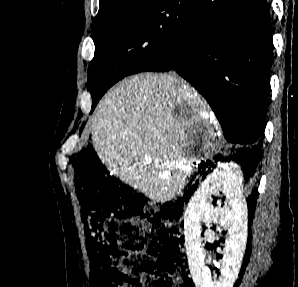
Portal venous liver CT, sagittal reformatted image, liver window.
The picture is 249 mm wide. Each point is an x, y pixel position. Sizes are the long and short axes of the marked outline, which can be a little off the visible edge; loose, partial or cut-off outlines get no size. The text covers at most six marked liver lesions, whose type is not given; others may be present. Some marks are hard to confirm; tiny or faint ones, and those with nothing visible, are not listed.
{"findings": "A lobulated hypoattenuating lesion is seen in the right hepatic lobe, toward the back; it measures about 53 by 37 mm overall on this plane.", "appearance": "It measures about 60 HU against about 90 HU in the liver around it. It may consist of adjoining lesions.", "impression": "Lobulated hypoattenuating lesion in the right hepatic lobe, up to 5.3 cm here."}